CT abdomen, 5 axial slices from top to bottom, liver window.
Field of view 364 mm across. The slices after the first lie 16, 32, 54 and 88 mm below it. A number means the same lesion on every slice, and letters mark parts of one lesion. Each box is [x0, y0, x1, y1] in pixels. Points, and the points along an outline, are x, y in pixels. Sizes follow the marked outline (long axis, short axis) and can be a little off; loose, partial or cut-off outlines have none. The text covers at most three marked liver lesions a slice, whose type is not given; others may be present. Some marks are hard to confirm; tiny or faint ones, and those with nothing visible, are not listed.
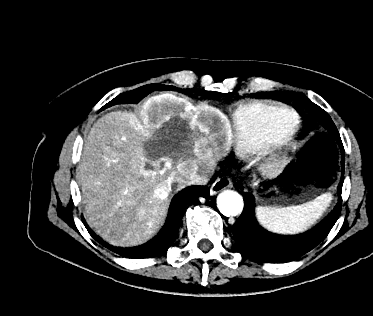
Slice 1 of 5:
There are four marked areas on this slice; they are parts of two liver lesions. (1a) Large hypoattenuating part, mostly in the left hepatic lobe, at (176, 137). (1b) Hyperattenuating part in the right hepatic lobe, at (159, 193). (2) 7 mm hypoattenuating lesion in the liver, within [172, 182, 178, 187]. At this size, lesion 2 is too small to characterize. Part 1a's attenuation is about 55 HU; the adjacent liver is about 75 HU. It is heterogeneous, ranging from about 20 to 95 HU.
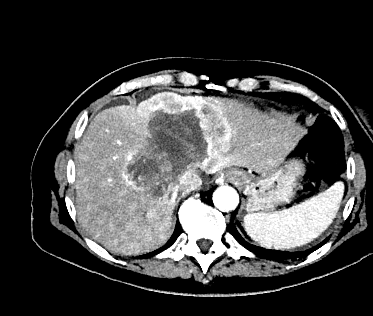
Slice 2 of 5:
(1) This slice shows a large lobulated heterogeneous lesion in the liver. It is heterogeneous, ranging from about 20 to 120 HU. It could be a cluster of lesions or two adjacent lesions that have merged. It lies at (183, 132).
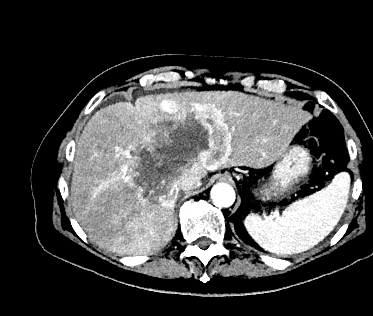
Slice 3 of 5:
This slice shows two marked areas that join into one lesion outside it. (1a) Lobulated hypoattenuating part, 109 x 76 mm overall, in the liver, within [131, 105, 229, 203]. (1b) Oval hyperattenuating part, 14 x 9 mm, in the liver, within [163, 100, 174, 111]. Part 1a is hypoattenuating to the liver parenchyma by about 35 HU (50 versus 85 HU). It is heterogeneous, ranging from about 25 to 105 HU.
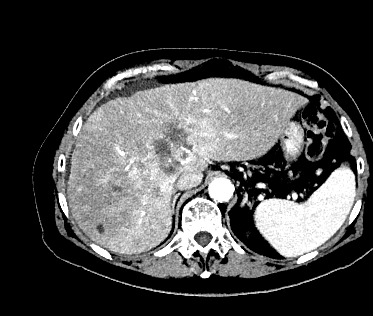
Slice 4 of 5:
This slice shows four marked areas, which belong to two liver lesions. (1a) Hypoattenuating part in the liver, at (169, 149). This slice passes near its lower end. (3) 9 mm hypoattenuating focal lesion in the right liver lobe, within [97, 224, 104, 232]. (1b) Hypoattenuating part in the right lobe, at (140, 165). It is larger on the slices above. Lesion 3 is too small to characterize. Part 1a is hypoattenuating to the liver parenchyma by about 35 HU (55 versus 90 HU). Its attenuation is heterogeneous, from about 30 to 90 HU.
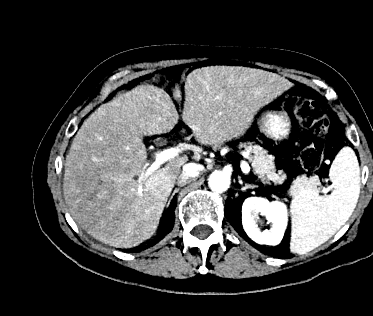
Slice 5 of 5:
(4) A hypoattenuating lesion is seen in the right lobe; it measures about 3 mm on this slice. At this size it is too small to characterize. Position: [134, 176, 136, 178].
Summary: These slices show four marked liver lesions in both lobes.